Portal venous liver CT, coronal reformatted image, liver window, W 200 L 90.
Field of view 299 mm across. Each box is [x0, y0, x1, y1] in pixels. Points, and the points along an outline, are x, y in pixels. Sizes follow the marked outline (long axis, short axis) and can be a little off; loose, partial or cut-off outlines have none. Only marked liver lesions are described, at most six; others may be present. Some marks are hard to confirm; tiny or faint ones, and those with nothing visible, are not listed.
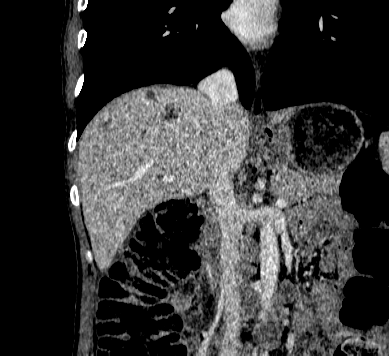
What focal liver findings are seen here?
Three focal liver lesions are marked on this plane. (1) Rounded poorly enhancing, hypoattenuating focal lesion, 15 by 12 mm, in the right lobe, within [161, 104, 178, 121]. (2) 9 mm hypoattenuating lesion in the right liver lobe, within [146, 90, 154, 99]. (3) Hypoattenuating focal lesion in the right lobe, at (107, 123).
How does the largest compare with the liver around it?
Lesion 1 measures about 50 HU against about 110 HU in the liver around it.